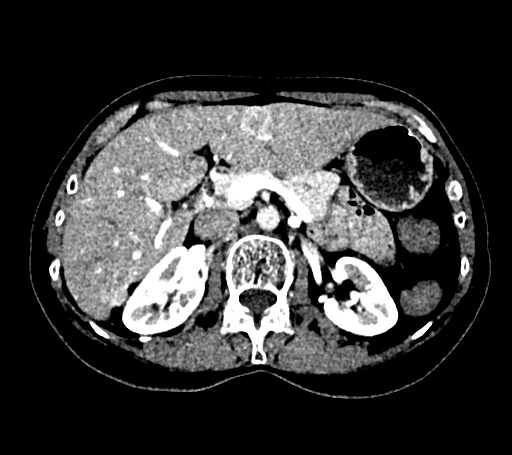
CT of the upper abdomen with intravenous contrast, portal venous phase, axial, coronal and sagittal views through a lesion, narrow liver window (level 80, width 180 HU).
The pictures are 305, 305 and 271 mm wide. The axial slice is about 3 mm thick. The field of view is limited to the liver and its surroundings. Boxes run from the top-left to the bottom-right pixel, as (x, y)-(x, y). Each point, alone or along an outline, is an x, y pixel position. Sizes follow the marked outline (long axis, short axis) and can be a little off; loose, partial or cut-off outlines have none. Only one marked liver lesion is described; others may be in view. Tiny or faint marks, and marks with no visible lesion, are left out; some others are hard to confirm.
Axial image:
This slice shows an almost isoattenuating lesion in the left lobe. Its attenuation is about 115 HU; the adjacent liver is about 110 HU. It lies at (256, 118).
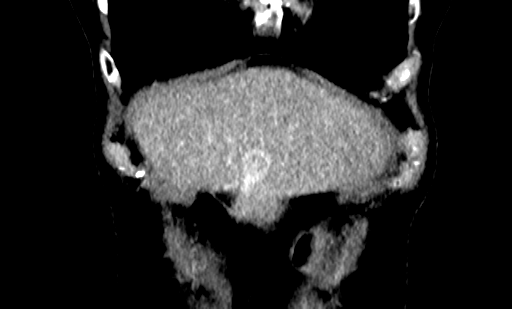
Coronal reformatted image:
13 by 12 mm. It lies within (246, 153)-(266, 172).
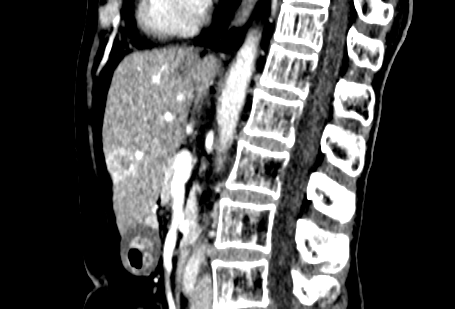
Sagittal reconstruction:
It lies at (117, 162).
Summary: Almost isoattenuating lesion in the left lobe.